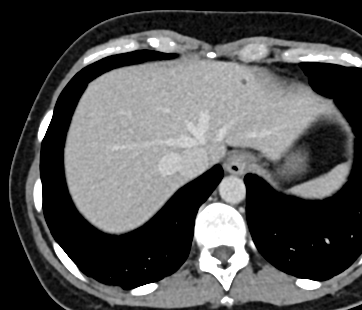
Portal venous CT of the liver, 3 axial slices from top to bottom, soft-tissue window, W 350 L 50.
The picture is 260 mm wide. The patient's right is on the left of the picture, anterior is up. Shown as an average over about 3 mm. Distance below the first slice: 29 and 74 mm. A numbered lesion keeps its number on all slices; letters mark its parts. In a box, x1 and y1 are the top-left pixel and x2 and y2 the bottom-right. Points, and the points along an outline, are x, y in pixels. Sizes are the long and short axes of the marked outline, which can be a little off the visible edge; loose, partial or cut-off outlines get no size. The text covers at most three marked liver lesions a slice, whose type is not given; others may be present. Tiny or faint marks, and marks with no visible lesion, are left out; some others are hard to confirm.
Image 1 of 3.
(1) Hypoattenuating focal lesion in the left hepatic lobe, about 0.5 cm. At this size it is too small to characterize. Its bounding box is x1=241 y1=79 x2=246 y2=84.
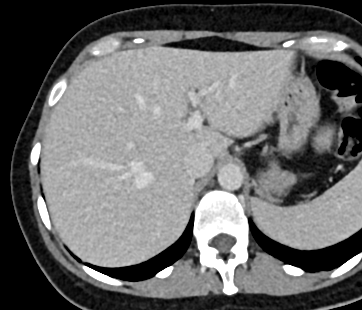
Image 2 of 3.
No marked lesion here. Liver attenuation is about 110 HU.
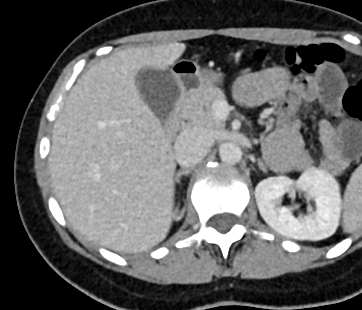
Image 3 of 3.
No liver lesion is outlined on this slice. Liver attenuation is about 110 HU.
Summary: One liver lesion is marked in the scan in the left lobe.